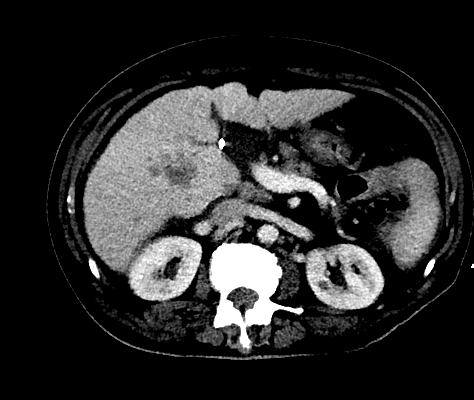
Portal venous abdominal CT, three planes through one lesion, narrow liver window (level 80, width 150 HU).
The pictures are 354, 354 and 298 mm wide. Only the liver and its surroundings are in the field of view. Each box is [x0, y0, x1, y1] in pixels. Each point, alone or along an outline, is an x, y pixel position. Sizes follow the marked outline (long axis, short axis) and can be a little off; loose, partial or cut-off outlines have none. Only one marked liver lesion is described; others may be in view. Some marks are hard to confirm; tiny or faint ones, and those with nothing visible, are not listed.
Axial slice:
There is an oval hypoattenuating lesion in the liver, measuring about 36 by 25 mm. Its attenuation is about 70 HU; the adjacent liver is about 100 HU. Location on the image: [149, 154, 196, 188].
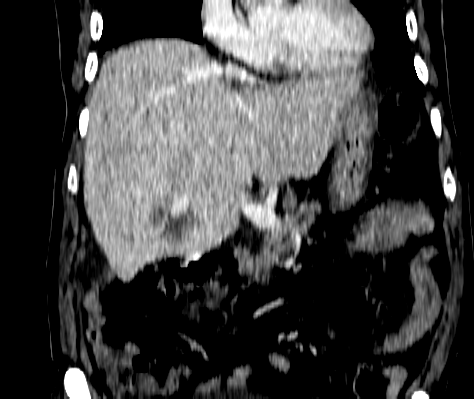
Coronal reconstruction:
Position: (177, 226).
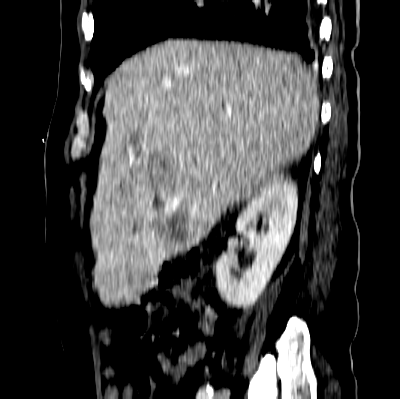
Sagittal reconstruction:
29 by 27 mm. Location on the image: [155, 208, 188, 244].
Conclusion: Oval hypoattenuating lesion in the liver.